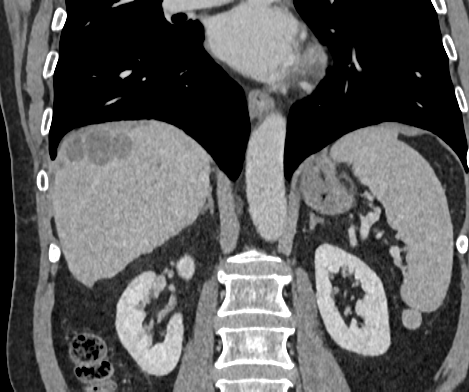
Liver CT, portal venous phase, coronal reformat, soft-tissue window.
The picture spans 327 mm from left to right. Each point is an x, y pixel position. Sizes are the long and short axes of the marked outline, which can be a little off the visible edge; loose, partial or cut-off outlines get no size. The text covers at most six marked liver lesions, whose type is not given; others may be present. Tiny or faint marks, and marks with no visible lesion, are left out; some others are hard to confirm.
There is a poorly enhancing, hypoattenuating mass lesion in the right hepatic lobe, measuring about 47 x 25 mm. Its attenuation is about 40 HU; the adjacent liver is about 90 HU.